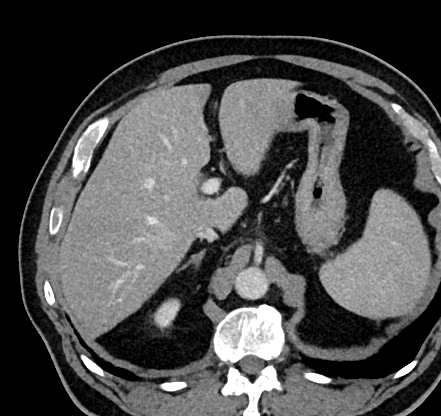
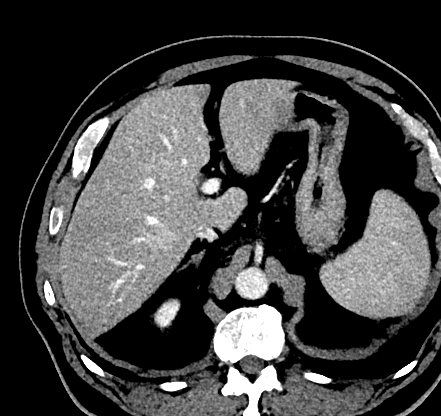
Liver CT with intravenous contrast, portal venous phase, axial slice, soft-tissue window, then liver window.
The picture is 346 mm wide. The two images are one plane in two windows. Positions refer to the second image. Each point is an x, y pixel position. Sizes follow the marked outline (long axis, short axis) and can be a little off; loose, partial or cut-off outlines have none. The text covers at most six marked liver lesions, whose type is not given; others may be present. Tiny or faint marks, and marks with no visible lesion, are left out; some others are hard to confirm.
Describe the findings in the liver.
Faintly hypoattenuating lesion in the left lobe.
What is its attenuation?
It measures about 55 HU against about 70 HU in the liver around it.
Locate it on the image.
Location on the image: (282, 113).